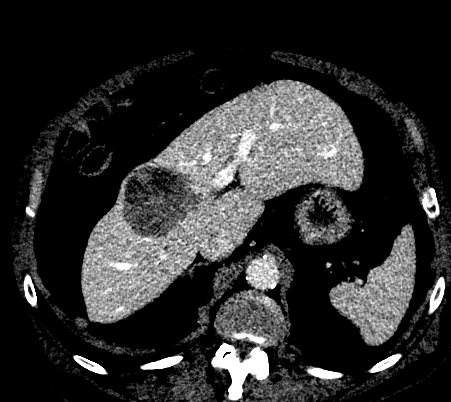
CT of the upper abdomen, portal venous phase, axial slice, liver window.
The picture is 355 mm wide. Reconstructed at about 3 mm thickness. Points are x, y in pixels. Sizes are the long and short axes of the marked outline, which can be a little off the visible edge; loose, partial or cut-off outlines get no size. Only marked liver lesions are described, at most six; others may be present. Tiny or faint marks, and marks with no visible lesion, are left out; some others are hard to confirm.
FINDINGS: A rounded hypoattenuating mass lesion is seen in the liver; it measures about 61 by 56 mm on this slice. It measures about 70 HU against about 130 HU in the liver around it. It is well circumscribed.
Summary: Rounded hypoattenuating mass lesion in the liver, up to 6.1 cm here.